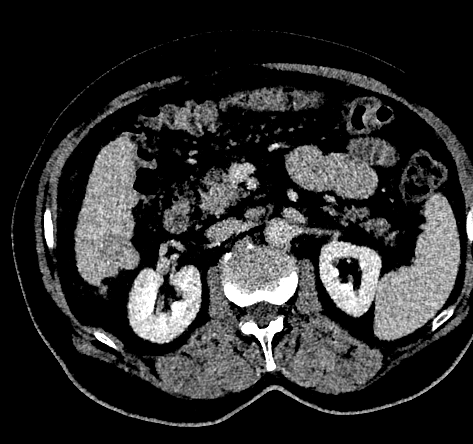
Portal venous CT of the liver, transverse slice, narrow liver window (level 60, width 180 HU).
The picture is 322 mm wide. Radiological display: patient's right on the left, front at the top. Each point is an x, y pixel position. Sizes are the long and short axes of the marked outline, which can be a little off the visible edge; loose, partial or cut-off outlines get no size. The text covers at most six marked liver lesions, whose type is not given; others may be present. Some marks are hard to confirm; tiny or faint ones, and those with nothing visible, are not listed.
There is a rounded faintly hypoattenuating lesion in the right lobe, measuring about 20 by 20 mm. It measures about 65 HU against about 80 HU in the liver around it. Position: (111, 246).